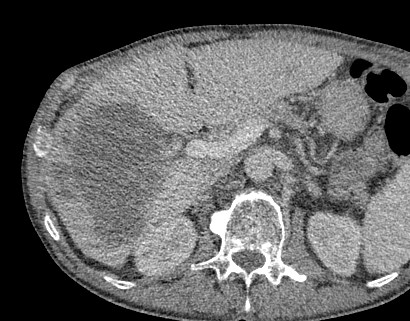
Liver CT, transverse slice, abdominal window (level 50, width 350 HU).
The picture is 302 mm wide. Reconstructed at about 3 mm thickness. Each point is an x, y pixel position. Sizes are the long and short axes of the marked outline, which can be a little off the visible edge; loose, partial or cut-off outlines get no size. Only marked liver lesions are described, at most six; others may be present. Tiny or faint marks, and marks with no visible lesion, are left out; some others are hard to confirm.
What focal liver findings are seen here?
Hypoattenuating lesion in the right liver lobe, about 10.6 x 8.2 cm.
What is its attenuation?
It is hypoattenuating to the liver parenchyma by about 45 HU (40 versus 85 HU).